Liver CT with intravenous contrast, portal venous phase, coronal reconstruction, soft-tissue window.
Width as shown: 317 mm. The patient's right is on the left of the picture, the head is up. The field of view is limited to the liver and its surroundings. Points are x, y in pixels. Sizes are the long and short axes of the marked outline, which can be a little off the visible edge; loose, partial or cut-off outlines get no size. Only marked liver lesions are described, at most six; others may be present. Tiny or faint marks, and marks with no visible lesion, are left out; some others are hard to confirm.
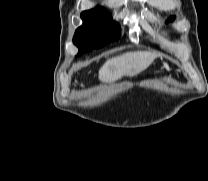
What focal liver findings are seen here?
This plane shows a hypoattenuating lesion in the left hepatic lobe, about 1.6 x 1.2 cm.
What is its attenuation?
It measures about 80 HU against about 105 HU in the liver around it.